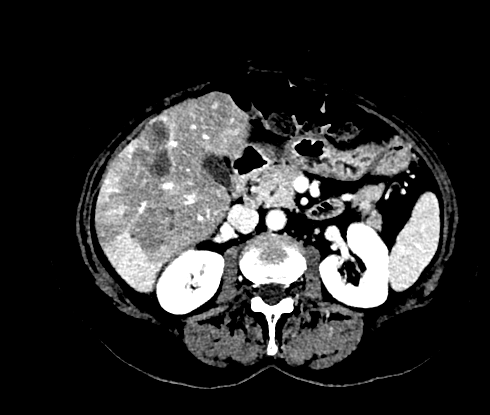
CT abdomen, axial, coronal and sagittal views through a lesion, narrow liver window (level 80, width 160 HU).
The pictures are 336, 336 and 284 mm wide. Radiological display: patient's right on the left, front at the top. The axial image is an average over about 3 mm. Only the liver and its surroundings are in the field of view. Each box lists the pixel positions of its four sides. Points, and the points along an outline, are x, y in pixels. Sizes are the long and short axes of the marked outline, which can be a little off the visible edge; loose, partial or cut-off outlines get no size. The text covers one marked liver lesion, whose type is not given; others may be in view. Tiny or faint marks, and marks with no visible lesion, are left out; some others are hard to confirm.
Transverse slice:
This slice shows a hypoattenuating mass mostly in the right hepatic lobe. It measures about 70 HU against about 95 HU in the liver around it. Its attenuation is heterogeneous, from about 40 to 105 HU. Position: (152, 153).
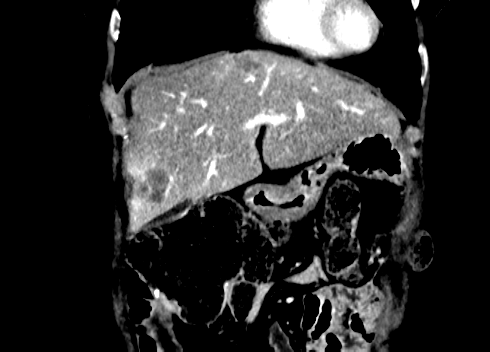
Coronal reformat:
2.5 x 2.0 cm. It lies within left=136, top=169, right=168, bottom=202.
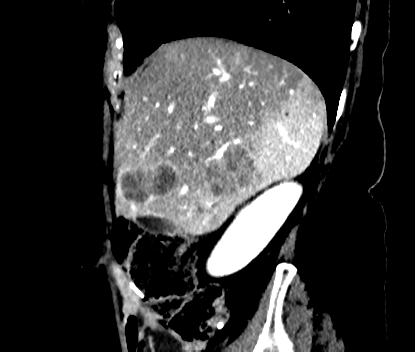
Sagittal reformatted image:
3.8 x 2.3 cm. Location on the image: left=121, top=165, right=176, bottom=202.
Summary: Hypoattenuating mass mostly in the right hepatic lobe.